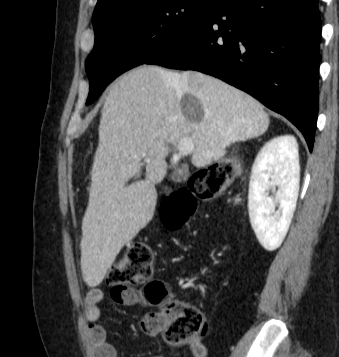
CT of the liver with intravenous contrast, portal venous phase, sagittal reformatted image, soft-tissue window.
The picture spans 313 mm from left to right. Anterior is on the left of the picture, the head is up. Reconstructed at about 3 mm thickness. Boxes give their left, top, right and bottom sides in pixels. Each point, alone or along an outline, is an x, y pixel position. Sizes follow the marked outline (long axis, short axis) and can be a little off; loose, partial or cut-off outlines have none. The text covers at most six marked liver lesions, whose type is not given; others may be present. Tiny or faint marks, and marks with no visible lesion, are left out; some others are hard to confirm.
FINDINGS: Ovoid hypoattenuating mass in the right liver lobe, about 31 x 20 mm. It is hypoattenuating to the liver parenchyma by about 75 HU (40 versus 115 HU). Its margin is well defined. Position: left=180, top=92, right=204, bottom=123.
Conclusion: Ovoid hypoattenuating mass, 3.1 cm, in the right liver lobe.